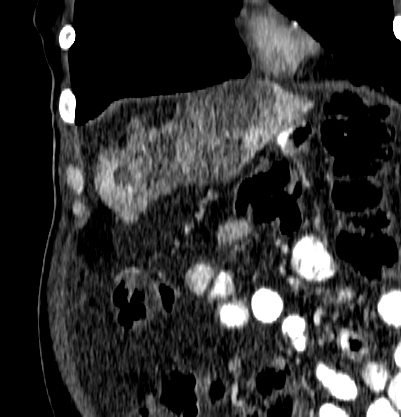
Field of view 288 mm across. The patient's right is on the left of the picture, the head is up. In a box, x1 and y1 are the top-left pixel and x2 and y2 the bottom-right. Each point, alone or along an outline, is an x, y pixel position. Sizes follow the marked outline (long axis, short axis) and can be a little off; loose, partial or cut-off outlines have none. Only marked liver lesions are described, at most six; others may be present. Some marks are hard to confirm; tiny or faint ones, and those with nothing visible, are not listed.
CT abdomen with intravenous contrast, portal venous phase, coronal reconstruction, liver window.
Description: Large hypoattenuating mass lesion mainly in the left lobe. Its attenuation is about 60 HU; the adjacent liver is about 95 HU. It is partially enhancing, ranging from about 35 to 95 HU. It may consist of adjoining lesions. Location on the image: (237, 109).
Impression: Large hypoattenuating mass lesion mainly in the left lobe.